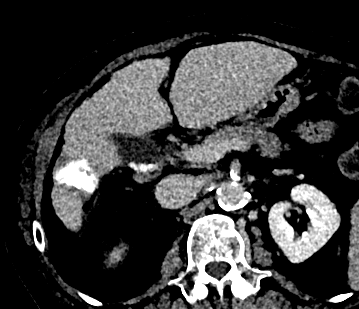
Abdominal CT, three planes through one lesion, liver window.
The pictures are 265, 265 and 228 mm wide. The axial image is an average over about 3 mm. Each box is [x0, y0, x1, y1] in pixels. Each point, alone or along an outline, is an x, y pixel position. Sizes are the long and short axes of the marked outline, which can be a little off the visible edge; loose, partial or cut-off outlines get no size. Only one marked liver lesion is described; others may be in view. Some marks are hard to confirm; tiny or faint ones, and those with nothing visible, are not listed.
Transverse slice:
Hyperattenuating lesion in the right liver lobe, subcapsular, about 34 by 25 mm. Its attenuation is heterogeneous. A markedly hyperattenuating focus of over 500 HU lies within it at (85, 182). Position: [54, 157, 97, 194].
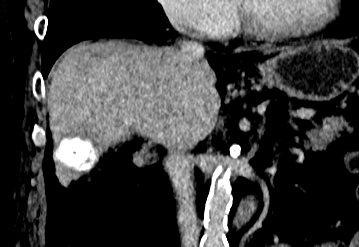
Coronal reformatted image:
32 by 26 mm. Its bounding box is [54, 137, 97, 171].
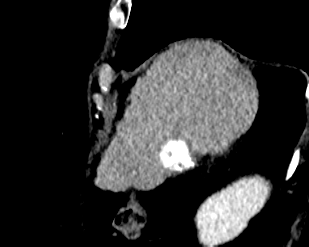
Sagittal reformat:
27 by 24 mm. Position: [159, 138, 194, 171].
Summary: The lesion spans 34 mm transverse, 28 mm anteroposterior and 26 mm craniocaudal, volume about 10 mL.